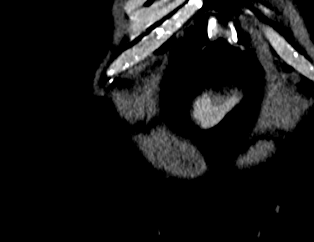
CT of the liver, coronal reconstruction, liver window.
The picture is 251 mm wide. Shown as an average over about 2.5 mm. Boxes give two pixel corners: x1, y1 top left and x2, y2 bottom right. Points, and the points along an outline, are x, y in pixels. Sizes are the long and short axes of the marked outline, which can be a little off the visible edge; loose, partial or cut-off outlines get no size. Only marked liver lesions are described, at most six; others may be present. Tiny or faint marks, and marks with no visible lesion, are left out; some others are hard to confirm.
FINDINGS: A rounded hypoattenuating focal lesion is seen in the left lobe; it measures about 1.3 x 1.1 cm on this plane. It is hypoattenuating to the liver parenchyma by about 35 HU (55 versus 90 HU). Its bounding box is x1=212 y1=92 x2=226 y2=105.
Conclusion: Rounded hypoattenuating focal lesion, 1.3 cm, in the left lobe.